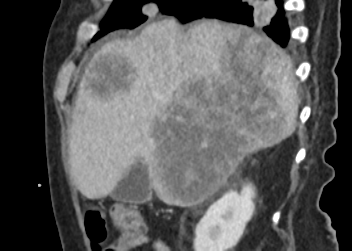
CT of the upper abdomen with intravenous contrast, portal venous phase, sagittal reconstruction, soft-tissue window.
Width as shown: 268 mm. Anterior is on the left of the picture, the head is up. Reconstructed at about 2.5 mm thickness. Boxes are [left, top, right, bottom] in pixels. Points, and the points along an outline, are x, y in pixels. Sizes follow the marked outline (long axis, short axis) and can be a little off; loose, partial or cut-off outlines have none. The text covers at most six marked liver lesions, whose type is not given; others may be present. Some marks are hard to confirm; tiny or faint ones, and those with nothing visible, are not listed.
One marked liver lesion appears as at least two separate parts on this plane. (1a) Hypoattenuating part, 143 by 89 mm overall, in the right liver lobe, within [151, 29, 287, 204]. (1b) Rounded hypoattenuating, poorly enhancing part, 41 by 36 mm, in the right lobe, toward the front, within [84, 51, 134, 101]. Part 1a's attenuation is about 50 HU; the adjacent liver is about 110 HU. It enhances only in part, measuring from about 30 to 85 HU. It may consist of adjoining lesions.